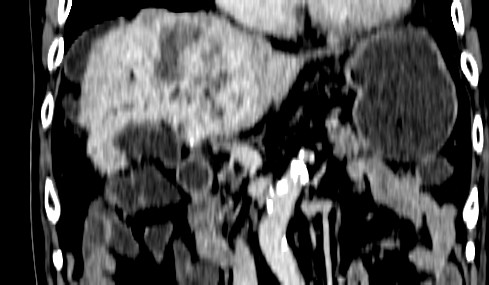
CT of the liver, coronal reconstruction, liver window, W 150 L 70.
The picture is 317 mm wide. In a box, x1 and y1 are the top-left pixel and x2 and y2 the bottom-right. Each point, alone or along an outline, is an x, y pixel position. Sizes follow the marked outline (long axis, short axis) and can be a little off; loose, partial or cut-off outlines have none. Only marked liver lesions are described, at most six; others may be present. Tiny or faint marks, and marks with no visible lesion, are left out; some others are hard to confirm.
FINDINGS: A large hypoattenuating mass is seen mostly in the right hepatic lobe. It measures about 80 HU against about 105 HU in the liver around it. It is heterogeneous, ranging from about 45 to 110 HU. Location on the image: (193, 68).
Impression: Large hypoattenuating mass mostly in the right hepatic lobe on this plane.